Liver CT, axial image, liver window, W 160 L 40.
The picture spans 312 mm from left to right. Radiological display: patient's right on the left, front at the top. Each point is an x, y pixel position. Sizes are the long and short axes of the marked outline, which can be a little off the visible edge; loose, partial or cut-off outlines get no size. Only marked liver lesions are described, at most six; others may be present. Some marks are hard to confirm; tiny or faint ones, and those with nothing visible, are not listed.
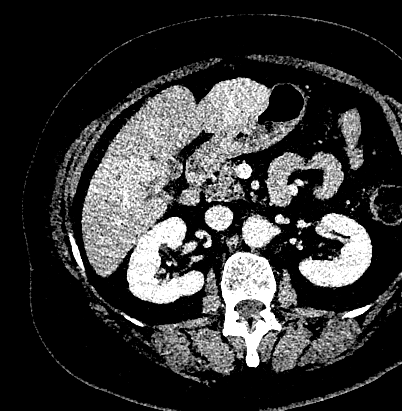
This slice shows a hypoattenuating lesion in the right lobe. It is hypoattenuating to the liver parenchyma by about 35 HU (35 versus 70 HU). Position: (151, 194).